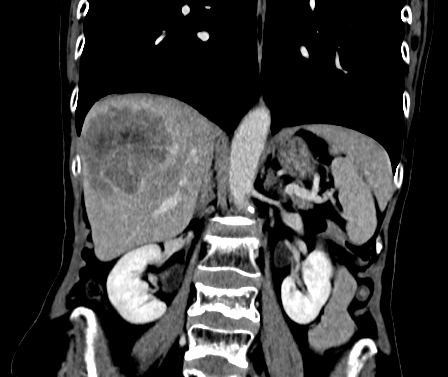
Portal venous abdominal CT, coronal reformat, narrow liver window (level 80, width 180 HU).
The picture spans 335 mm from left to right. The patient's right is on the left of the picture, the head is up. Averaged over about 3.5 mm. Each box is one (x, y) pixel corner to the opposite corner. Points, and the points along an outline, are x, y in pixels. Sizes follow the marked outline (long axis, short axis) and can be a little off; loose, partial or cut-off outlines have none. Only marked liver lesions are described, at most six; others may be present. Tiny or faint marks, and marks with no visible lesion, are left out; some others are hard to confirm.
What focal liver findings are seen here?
There is a hypoattenuating lesion in the right liver lobe, measuring about 76 by 63 mm.
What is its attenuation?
It is hypoattenuating to the liver parenchyma by about 20 HU (65 versus 85 HU).
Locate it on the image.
Its edge follows 112,103 125,103 127,107 136,107 137,110 160,116 170,142 165,161 155,171 143,176 136,192 118,192 110,197 101,197 89,183 83,151 84,135 89,120 104,114 100,107 110,107.